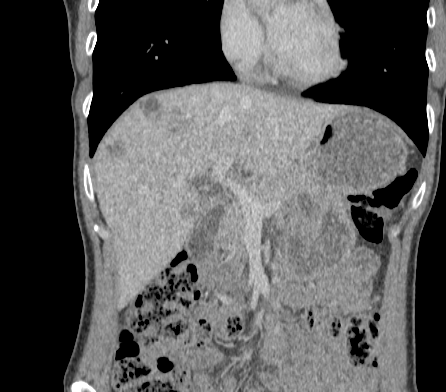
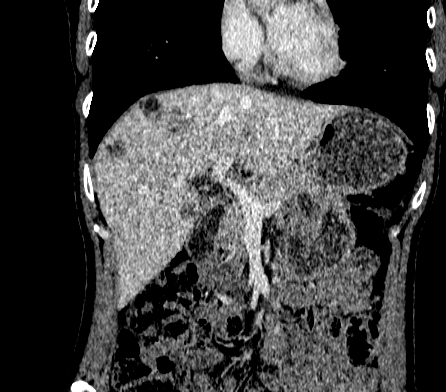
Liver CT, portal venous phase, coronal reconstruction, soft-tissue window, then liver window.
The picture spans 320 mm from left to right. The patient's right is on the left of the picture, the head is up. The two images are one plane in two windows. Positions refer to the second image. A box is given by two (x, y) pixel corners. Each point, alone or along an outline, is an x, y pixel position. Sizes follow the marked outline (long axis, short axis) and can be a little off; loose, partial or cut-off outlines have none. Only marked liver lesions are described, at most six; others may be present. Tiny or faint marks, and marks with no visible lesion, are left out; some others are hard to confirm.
{"findings": "This plane shows three marked liver lesions. (1) Hypoattenuating lesion in the liver, at (154, 109). (2) 14 by 14 mm rounded poorly enhancing, hypoattenuating lesion in the right hepatic lobe, within (106, 140)-(125, 158). (3) Rounded hypoattenuating, poorly enhancing lesion, 13 by 12 mm, in the liver, within (180, 204)-(197, 218).", "appearance": "Lesion 1 is hypoattenuating to the liver parenchyma by about 30 HU (70 versus 100 HU). It is partially enhancing, ranging from about 15 to 100 HU. It could be a cluster of lesions or two adjacent lesions that have merged.", "impression": "Multiple liver lesions. All are hypoattenuating to the liver."}